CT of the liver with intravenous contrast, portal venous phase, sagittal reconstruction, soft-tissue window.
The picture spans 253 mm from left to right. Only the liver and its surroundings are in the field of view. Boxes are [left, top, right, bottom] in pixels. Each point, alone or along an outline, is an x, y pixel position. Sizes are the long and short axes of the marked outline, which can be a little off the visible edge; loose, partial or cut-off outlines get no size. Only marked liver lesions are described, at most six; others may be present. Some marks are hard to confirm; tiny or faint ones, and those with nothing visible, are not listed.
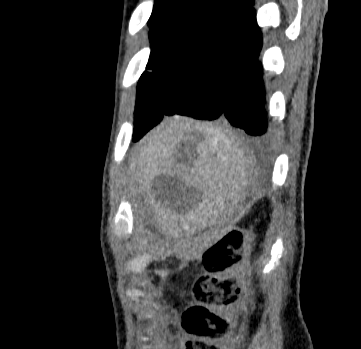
Description: Two focal liver lesions are marked on this plane. (1) Hypoattenuating, poorly enhancing mass, 38 by 27 mm, in the right lobe, within [151, 173, 202, 213]. (2) Poorly enhancing, hypoattenuating mass, 30 by 19 mm, in the right lobe, within [172, 130, 204, 166]. Lesion 1's attenuation is about 35 HU; the adjacent liver is about 85 HU.
Summary: Multiple liver lesions in the right lobe, up to 3.8 cm here.